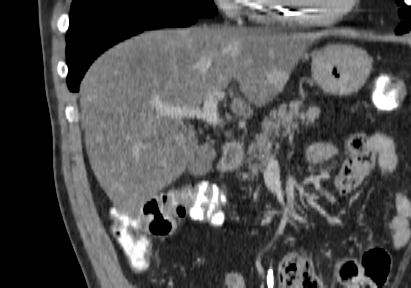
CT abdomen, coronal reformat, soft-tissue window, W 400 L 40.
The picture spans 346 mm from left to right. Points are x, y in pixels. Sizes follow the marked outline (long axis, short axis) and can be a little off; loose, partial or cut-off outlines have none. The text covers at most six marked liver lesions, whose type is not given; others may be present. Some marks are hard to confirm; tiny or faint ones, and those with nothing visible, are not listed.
Findings: A lesion is seen in the left liver lobe, abutting the liver capsule; it measures about 1.7 x 1.5 cm on this plane.
Summary: Lesion in the left liver lobe, 1.7 cm on this plane.